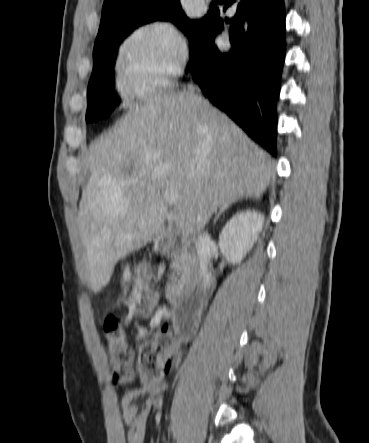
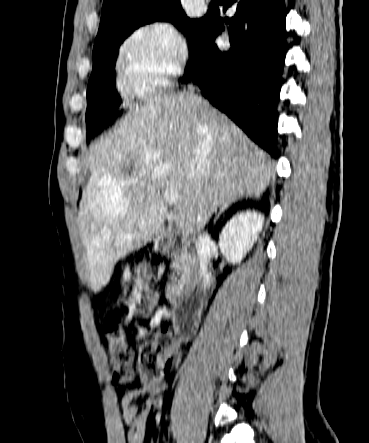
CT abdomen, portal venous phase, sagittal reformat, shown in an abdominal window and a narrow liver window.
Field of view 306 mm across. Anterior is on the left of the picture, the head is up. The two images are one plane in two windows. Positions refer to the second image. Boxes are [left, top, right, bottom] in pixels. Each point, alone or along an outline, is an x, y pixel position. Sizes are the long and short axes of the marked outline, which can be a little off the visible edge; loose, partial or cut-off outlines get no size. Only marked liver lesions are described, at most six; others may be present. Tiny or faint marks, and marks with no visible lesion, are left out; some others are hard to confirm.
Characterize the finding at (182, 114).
Lobulated lesion in the liver. Only its margin lies in this plane. Its outline is notched, as when neighboring lesions touch.
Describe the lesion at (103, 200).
Hyperattenuating lesion mostly in the left hepatic lobe.
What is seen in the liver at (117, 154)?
Mass in the liver.